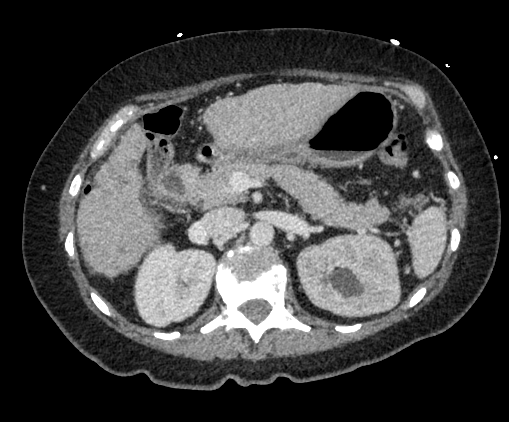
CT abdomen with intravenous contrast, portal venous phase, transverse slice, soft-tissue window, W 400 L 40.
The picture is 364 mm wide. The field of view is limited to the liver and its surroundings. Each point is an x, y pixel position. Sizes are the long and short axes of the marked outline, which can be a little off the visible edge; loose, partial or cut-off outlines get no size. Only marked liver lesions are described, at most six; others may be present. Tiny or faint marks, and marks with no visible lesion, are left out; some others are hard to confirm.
Findings: There is a hypoattenuating focal lesion in the right hepatic lobe. This slice passes near its lower end. It lies at (121, 249).
Impression: Hypoattenuating focal lesion in the right hepatic lobe.